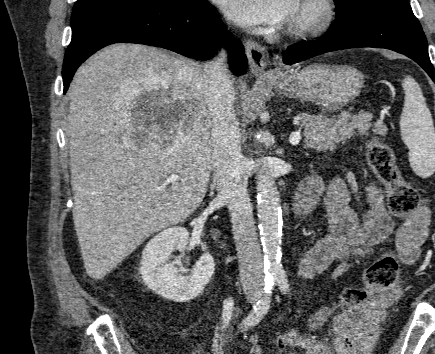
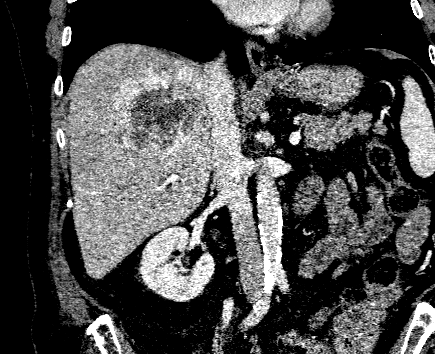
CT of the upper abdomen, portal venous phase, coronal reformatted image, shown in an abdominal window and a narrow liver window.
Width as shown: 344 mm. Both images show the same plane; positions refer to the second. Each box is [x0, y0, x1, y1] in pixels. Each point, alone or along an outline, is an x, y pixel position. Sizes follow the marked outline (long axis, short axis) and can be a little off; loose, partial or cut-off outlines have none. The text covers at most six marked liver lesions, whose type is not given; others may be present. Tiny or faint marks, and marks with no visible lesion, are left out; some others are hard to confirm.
Findings: This plane shows two marked areas that join into one lesion outside it. (1a) Large lobulated heterogeneously enhancing part mainly in the right lobe, at (159, 112). (1b) Hyperattenuating part, in the liver, at (182, 75). Part 1a is partially enhancing, ranging from about 15 to 135 HU. It may consist of adjoining lesions.